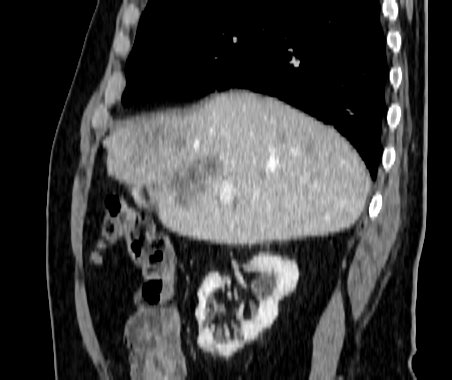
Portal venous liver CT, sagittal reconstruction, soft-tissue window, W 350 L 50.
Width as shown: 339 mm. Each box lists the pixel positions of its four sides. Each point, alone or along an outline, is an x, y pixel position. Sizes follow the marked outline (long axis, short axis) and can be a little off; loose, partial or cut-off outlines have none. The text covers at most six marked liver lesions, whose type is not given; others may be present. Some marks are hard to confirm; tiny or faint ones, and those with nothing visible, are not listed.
- Findings: Two focal liver lesions are marked on this plane. (1) Large lobulated hypoattenuating mass lesion in the liver, at (157, 144). (2) 10 x 7 mm ovoid hypoattenuating lesion in the right lobe, within left=277, top=132, right=285, bottom=143.
- Appearance: Lesion 1's attenuation is about 75 HU; the adjacent liver is about 110 HU. It shows heterogeneous contrast enhancement, from about 40 to 105 HU. Its outline is notched, as when neighboring lesions touch.
- Impression: Two liver lesions on this plane.